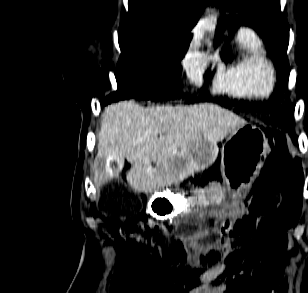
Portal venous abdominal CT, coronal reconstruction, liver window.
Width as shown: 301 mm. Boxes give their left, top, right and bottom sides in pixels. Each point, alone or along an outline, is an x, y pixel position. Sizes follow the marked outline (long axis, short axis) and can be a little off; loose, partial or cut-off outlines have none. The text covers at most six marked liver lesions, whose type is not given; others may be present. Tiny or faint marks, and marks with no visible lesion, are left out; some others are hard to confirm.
FINDINGS: This plane shows two marked liver lesions. (1) Hypoattenuating mass lesion in the liver, at (199, 150). (2) Hypoattenuating lesion in the right liver lobe, at (113, 164). Only its margin lies in this plane. Lesion 1 is hypoattenuating to the liver parenchyma by about 20 HU (95 versus 115 HU). Its outline is notched, as when neighboring lesions touch.
Conclusion: Multiple liver lesions.